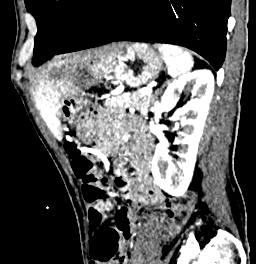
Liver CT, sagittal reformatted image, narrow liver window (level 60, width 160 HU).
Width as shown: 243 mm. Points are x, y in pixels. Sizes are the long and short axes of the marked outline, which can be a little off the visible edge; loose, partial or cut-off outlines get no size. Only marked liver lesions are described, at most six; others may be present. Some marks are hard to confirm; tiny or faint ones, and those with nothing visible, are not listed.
Description: Slightly hypoattenuating mass lesion in the left hepatic lobe, subcapsular, about 46 x 33 mm. Its attenuation is about 70 HU; the adjacent liver is about 85 HU.
Summary: Slightly hypoattenuating mass lesion in the left hepatic lobe, 4.6 cm on this plane.